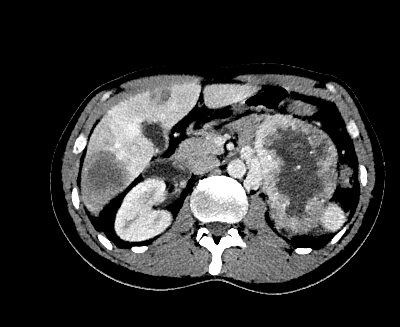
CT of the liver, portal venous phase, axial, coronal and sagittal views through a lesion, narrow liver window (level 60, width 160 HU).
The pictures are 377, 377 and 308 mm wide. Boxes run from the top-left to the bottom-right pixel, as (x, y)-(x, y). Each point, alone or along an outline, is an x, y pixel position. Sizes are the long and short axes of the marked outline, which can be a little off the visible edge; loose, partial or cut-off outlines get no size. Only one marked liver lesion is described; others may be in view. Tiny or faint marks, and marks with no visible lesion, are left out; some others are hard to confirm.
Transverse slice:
There is a round hypoattenuating, poorly enhancing lesion in the right lobe, measuring about 4.5 x 4.3 cm. It measures about 50 HU against about 85 HU in the liver around it. Its outline runs through (94, 151) (110, 152) (114, 156) (115, 159) (123, 166) (126, 173) (126, 180) (123, 185) (113, 191) (101, 194) (89, 194) (85, 191) (83, 186) (83, 174) (85, 162) (88, 155).
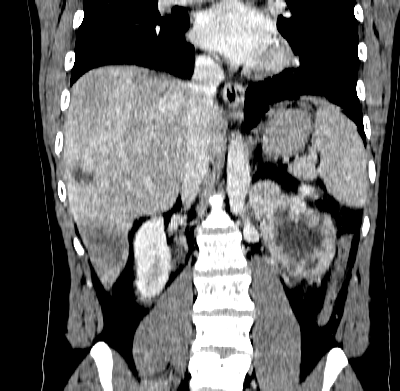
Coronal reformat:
5.3 x 3.4 cm. Its outline runs through (87, 221) (99, 221) (109, 229) (112, 229) (113, 232) (120, 234) (123, 240) (124, 256) (118, 267) (114, 269) (100, 269) (98, 267) (98, 263) (93, 258) (87, 242) (81, 233) (81, 225).
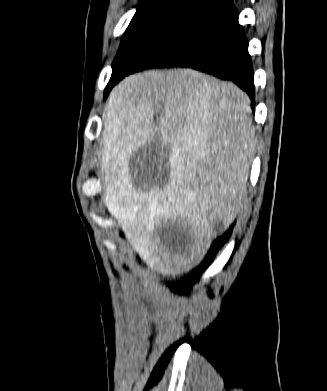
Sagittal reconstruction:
It lies at (172, 240).
Conclusion: Round hypoattenuating, poorly enhancing lesion in the right lobe.